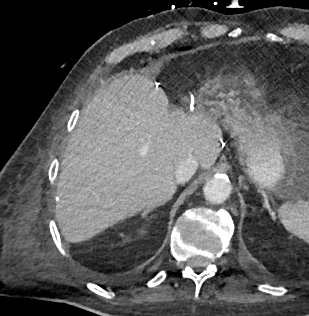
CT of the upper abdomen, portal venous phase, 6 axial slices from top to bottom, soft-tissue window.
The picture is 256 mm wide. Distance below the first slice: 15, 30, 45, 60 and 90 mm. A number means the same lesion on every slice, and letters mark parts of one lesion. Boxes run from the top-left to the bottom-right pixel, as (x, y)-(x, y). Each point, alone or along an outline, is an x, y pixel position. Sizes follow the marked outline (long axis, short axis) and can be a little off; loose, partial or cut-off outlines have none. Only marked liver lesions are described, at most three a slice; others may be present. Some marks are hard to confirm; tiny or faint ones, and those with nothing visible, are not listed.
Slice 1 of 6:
No liver lesion is outlined on this slice.
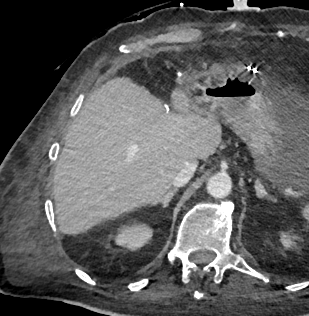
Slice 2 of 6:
No focal liver lesion is marked on this slice.
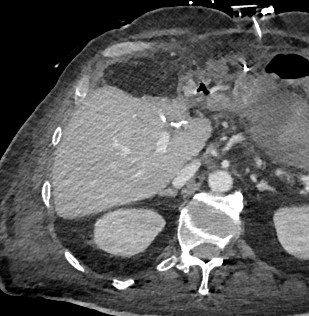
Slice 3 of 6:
No liver lesion is outlined on this slice.
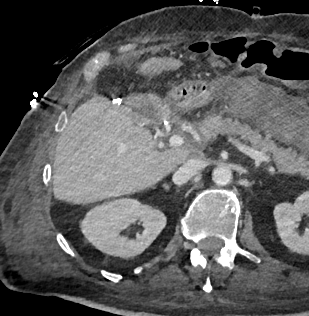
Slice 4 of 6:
No liver lesion is outlined on this slice.
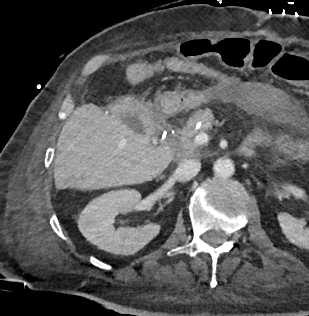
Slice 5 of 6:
No focal liver lesion is marked on this slice.
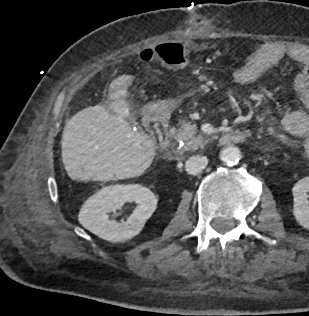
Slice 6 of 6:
No marked lesion here.
Impression: No focal liver lesion is marked in this scan.